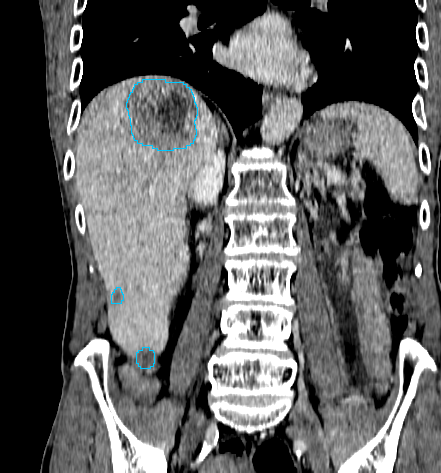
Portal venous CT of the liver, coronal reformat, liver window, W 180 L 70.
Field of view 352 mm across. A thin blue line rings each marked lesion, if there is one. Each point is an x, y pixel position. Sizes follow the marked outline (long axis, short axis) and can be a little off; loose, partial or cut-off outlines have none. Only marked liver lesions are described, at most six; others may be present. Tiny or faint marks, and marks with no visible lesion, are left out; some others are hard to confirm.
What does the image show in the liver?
Three marked liver lesions are seen on this plane. (1) Hypoattenuating lesion, 6.4 x 5.9 cm, in the right liver lobe, at (162, 114). (2) Hypoattenuating, poorly enhancing focal lesion, 1.6 x 1.4 cm, in the right lobe, at (145, 358). (3) 1.3 x 0.9 cm ovoid hypoattenuating, poorly enhancing lesion in the right liver lobe, at (117, 296).
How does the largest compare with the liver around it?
Lesion 1 measures about 60 HU against about 95 HU in the liver around it. It enhances only in part, measuring from about 20 to 90 HU.